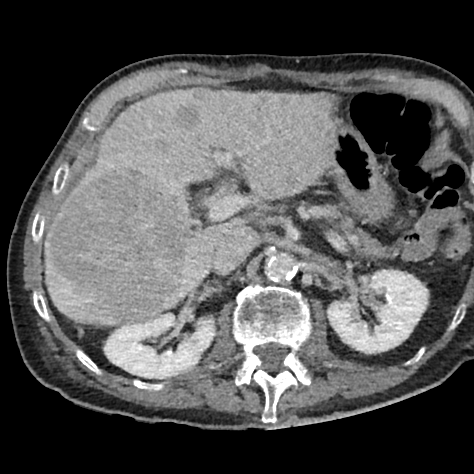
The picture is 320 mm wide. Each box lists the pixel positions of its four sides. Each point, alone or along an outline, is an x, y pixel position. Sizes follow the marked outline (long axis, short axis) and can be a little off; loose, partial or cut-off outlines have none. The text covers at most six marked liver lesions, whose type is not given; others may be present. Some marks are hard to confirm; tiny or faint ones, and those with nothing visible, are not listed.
Portal venous CT of the liver, axial image, abdominal window (level 50, width 400 HU).
- Findings: This slice shows three marked liver lesions. (1) Large hypoattenuating lesion, mostly in the right hepatic lobe, at (121, 224). (2) Hypoattenuating focal lesion, 1.7 x 1.7 cm, in the liver, within left=175, top=105, right=198, bottom=128. (3) 0.8 x 0.6 cm hypoattenuating focal lesion in the liver, within left=157, top=141, right=167, bottom=150.
- Appearance: Lesion 1 measures about 95 HU against about 120 HU in the liver around it.
- Impression: Multiple liver lesions. All are hypoattenuating to the liver.